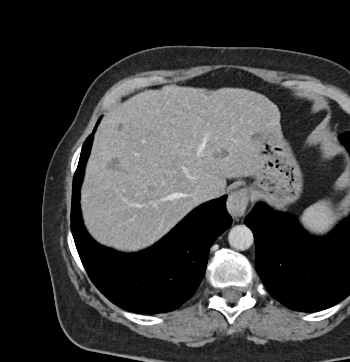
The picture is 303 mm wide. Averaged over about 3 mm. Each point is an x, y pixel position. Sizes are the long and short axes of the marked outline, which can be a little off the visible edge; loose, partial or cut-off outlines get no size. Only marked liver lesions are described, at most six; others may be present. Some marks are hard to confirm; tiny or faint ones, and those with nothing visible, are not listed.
CT of the upper abdomen, portal venous phase, axial slice, soft-tissue window.
FINDINGS: At least three marked liver lesions are seen on this slice. (1) Hypoattenuating, poorly enhancing lesion, 1.2 x 1.1 cm, in the right hepatic lobe, at (114, 164). (2) 1.4 x 0.8 cm oval hypoattenuating lesion in the left hepatic lobe, at (223, 153). (3) Hypoattenuating lesion, 0.5 cm, in the right lobe, toward the front, at (120, 126). At this size, lesion 3 is too small to characterize. Lesion 1 measures about 45 HU against about 90 HU in the liver around it.
Summary: Multiple liver lesions in both lobes, up to 1.4 cm here. All are hypoattenuating to the liver.